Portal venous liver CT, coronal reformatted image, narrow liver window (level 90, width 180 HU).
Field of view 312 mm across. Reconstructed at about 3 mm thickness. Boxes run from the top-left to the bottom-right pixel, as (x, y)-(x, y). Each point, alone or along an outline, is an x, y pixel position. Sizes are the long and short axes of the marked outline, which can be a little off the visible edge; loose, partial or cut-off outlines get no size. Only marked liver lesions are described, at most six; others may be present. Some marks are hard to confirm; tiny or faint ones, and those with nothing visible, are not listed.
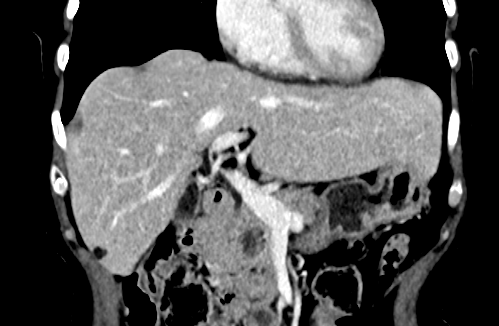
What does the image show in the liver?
There is a round hypoattenuating focal lesion in the right hepatic lobe, measuring about 1.0 x 0.8 cm.
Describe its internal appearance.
It measures about 10 HU against about 120 HU in the liver around it. It is well defined.
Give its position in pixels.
It lies within (92, 246)-(106, 258).